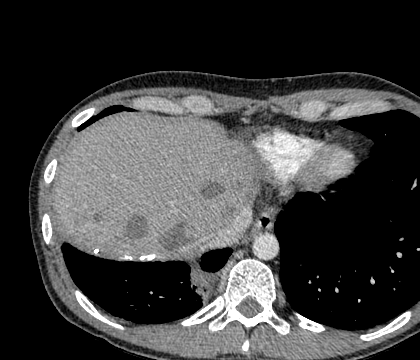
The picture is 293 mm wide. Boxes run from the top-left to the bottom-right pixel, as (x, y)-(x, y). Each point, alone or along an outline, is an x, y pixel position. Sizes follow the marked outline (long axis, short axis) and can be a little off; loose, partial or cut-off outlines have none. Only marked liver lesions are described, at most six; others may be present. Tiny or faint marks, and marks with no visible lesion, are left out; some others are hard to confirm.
CT abdomen, transverse slice, soft-tissue window.
Description: There are five marked areas on this slice; they are parts of four liver lesions. (1) Ovoid hypoattenuating lesion, 2.4 x 1.8 cm, in the right liver lobe, posteriorly, outline (179, 221) (184, 221) (186, 223) (190, 241) (177, 250) (167, 251) (161, 246) (159, 240) (167, 230). (2) Hypoattenuating lesion in the right liver lobe, toward the back, at (136, 228). It is larger on the slices below. (3a) Ovoid hypoattenuating part, 1.8 x 1.3 cm, in the liver, outline (208, 181) (219, 182) (225, 187) (224, 193) (219, 198) (206, 199) (202, 196) (200, 190) (203, 184). (3b) Hypoattenuating part in the liver, at (229, 211). (4) Hypoattenuating lesion, 0.6 cm, in the right liver lobe, outline (97, 213) (101, 216) (100, 220) (98, 221) (94, 220) (93, 218) (93, 216). Lesion 4 is too small to characterize. Lesion 1 measures about 30 HU against about 85 HU in the liver around it.
Conclusion: Multiple liver lesions. All are hypoattenuating to the liver.